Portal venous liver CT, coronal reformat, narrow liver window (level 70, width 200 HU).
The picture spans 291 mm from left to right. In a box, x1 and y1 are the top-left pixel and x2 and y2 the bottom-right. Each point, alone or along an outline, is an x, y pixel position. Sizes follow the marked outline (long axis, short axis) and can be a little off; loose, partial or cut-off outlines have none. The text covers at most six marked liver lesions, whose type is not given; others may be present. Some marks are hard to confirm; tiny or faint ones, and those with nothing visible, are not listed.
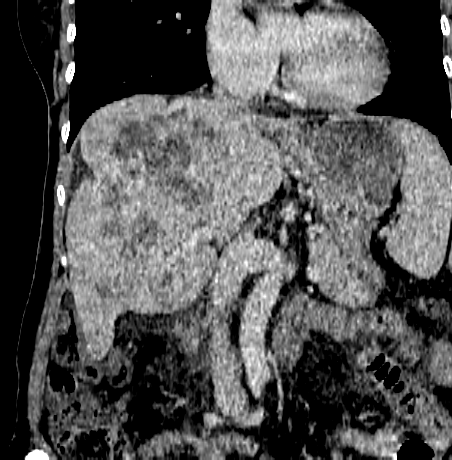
- Findings: This plane shows five marked areas, which belong to three liver lesions. (1a) Large hypoattenuating part in the right hepatic lobe, at (144, 155). (1b) Hypoattenuating part in the right liver lobe, at (137, 240). (2) Mildly hypoattenuating lesion, in the right hepatic lobe, at (162, 288). (3) Hypoattenuating focal lesion, in the right hepatic lobe, at (123, 291). Only its margin lies in this plane. (1c) Hypoattenuating part in the liver, at (201, 133).
- Appearance: Part 1a is hypoattenuating to the liver parenchyma by about 35 HU (55 versus 90 HU). It enhances only in part, measuring from about 30 to 90 HU. It may consist of adjoining lesions.
- Impression: Multiple liver lesions. All are hypoattenuating to the liver.